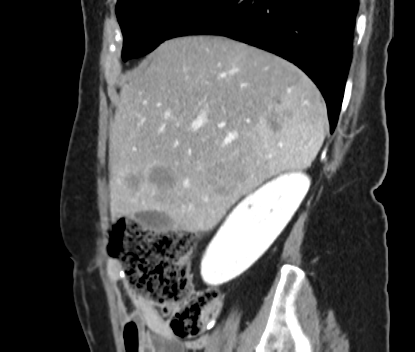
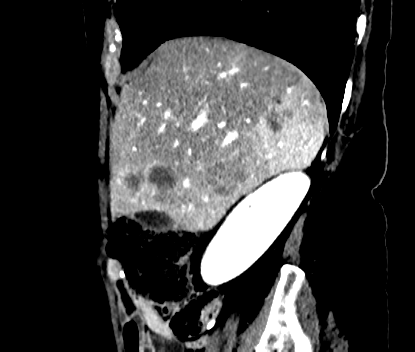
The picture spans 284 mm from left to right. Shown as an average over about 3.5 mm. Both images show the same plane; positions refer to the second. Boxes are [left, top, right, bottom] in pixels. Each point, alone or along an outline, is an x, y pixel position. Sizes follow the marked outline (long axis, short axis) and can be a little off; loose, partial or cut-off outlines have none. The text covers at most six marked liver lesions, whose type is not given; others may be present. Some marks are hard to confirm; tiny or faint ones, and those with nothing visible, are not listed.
Abdominal CT, sagittal reconstruction, shown in an abdominal window and a narrow liver window.
- Findings: This plane shows three marked liver lesions. (1) Slightly hypoattenuating mass lesion, in the right lobe, at (226, 176). (2) Lobulated hypoattenuating lesion, 35 by 19 mm overall, mainly in the right lobe, outline 155,166 164,166 165,168 170,169 175,178 175,183 172,187 164,192 158,192 149,183 144,184 139,192 133,192 128,187 125,180 128,175 137,174 138,172 146,175. (3) Lesion in the right lobe, toward the back, at (274, 120). This plane passes near its edge.
- Appearance: Lesion 1 is hypoattenuating to the liver parenchyma by about 15 HU (90 versus 105 HU).
- Impression: Multiple liver lesions in the right lobe.